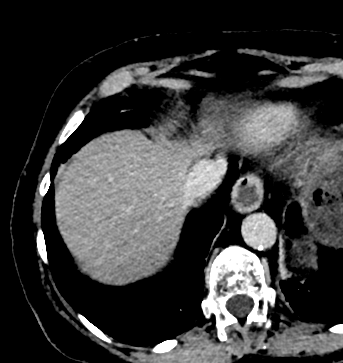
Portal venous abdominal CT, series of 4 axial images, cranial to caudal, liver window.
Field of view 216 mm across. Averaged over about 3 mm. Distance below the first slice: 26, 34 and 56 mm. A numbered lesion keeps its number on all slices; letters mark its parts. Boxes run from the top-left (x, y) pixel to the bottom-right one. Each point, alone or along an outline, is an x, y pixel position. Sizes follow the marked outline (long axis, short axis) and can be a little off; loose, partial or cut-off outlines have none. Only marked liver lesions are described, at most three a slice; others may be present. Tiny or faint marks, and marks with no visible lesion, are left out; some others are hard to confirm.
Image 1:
No marked lesion here. The liver measures about 70 HU.
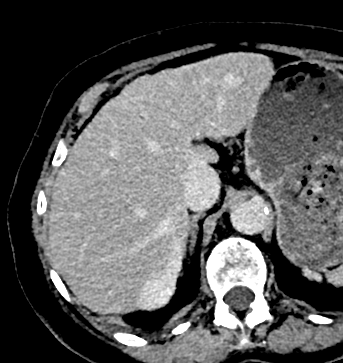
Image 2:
(1) An ovoid hyperattenuating lesion is seen in the right lobe, posteriorly; it measures about 2.5 x 1.8 cm on this slice. It measures about 110 HU against about 75 HU in the liver around it. Position: (138, 279) to (172, 310).
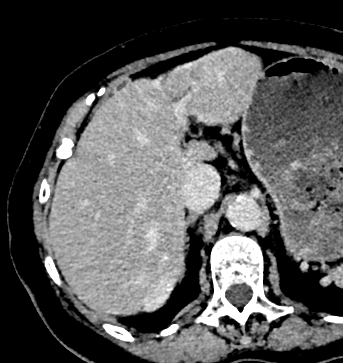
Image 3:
(1) A hyperattenuating focal lesion is seen in the right hepatic lobe, posteriorly. It measures about 110 HU against about 85 HU in the liver around it. Position: (157, 301).
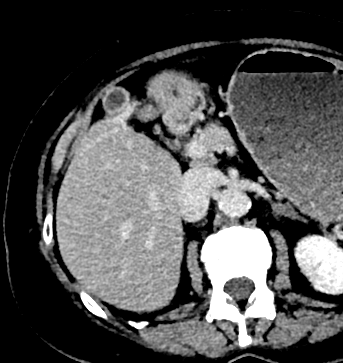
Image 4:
No liver lesion is outlined on this slice. Liver attenuation is about 80 HU.
IMPRESSION: The scan holds one marked liver lesion in the right lobe.